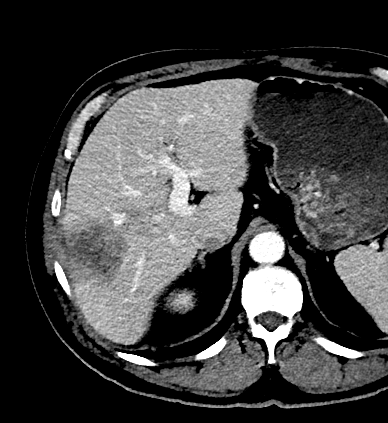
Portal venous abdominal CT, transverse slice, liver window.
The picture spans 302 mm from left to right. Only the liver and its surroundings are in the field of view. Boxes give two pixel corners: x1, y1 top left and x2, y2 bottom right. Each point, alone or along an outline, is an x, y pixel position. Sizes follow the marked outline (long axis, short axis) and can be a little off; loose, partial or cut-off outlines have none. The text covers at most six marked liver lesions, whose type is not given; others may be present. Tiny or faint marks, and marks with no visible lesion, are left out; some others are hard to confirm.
FINDINGS: A rounded poorly enhancing, hypoattenuating mass is seen in the right hepatic lobe; it measures about 5.2 x 5.1 cm on this slice. It is hypoattenuating to the liver parenchyma by about 30 HU (60 versus 90 HU). It lies within x1=62 y1=220 x2=126 y2=283.
IMPRESSION: Rounded poorly enhancing, hypoattenuating mass in the right hepatic lobe, up to 5.2 cm here.